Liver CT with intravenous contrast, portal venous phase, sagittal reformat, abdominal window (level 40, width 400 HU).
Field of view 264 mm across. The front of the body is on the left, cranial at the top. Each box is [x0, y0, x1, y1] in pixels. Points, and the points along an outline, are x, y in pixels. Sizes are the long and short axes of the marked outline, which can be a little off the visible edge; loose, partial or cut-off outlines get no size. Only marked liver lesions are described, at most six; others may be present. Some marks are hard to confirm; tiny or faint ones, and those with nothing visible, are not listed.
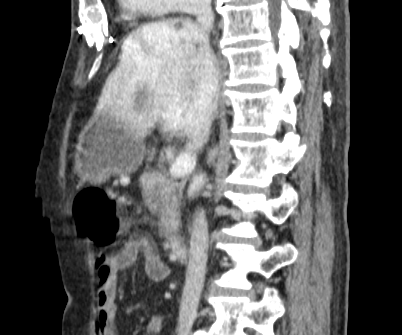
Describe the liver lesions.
There is a large lobulated hyperattenuating mass lesion in the liver.
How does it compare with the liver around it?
It is hyperattenuating to the liver parenchyma by about 25 HU (165 versus 140 HU). It enhances unevenly, from about 115 to 205 HU. It may consist of adjoining lesions.
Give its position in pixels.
Position: (169, 57).